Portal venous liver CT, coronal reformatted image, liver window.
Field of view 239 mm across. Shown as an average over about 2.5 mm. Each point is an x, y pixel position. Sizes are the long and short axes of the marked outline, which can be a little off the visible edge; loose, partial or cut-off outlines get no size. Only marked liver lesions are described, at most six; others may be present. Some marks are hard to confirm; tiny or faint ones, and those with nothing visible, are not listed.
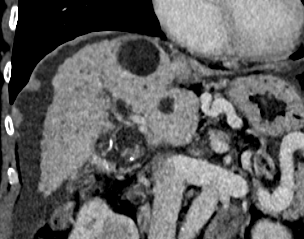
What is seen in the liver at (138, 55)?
Rounded hypoattenuating focal lesion in the liver, about 3.4 x 2.9 cm. Its attenuation is about 10 HU; the adjacent liver is about 90 HU. Its margin is well defined.
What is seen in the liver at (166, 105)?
Round hypoattenuating focal lesion in the liver. Only its margin lies in this plane. It measures about 15 HU against about 95 HU in the liver around it. Its margin is well defined.